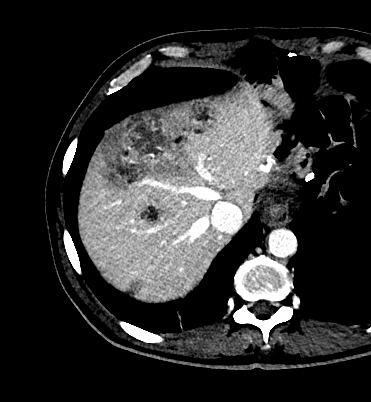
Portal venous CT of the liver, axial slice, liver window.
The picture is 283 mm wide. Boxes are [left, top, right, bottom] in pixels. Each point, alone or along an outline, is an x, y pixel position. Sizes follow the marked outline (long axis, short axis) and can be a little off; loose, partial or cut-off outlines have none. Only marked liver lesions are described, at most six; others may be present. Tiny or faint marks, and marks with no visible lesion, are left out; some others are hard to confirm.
Four marked liver lesions are seen on this slice. (1) Large hypoattenuating lesion mainly in the right lobe, at (143, 146). (2) Round hypoattenuating lesion, 16 by 14 mm, in the liver, outline 196,105 204,105 210,110 209,119 204,122 201,122 195,120 192,117 192,109. (3) Rounded hypoattenuating, poorly enhancing lesion in the right lobe, at (150, 213). It is larger on the slices above. (4) Hypoattenuating lesion, in the right lobe, posteriorly, at (135, 285). It is larger on the slices below. Lesion 1 measures about 85 HU against about 115 HU in the liver around it. It shows heterogeneous contrast enhancement, from about 55 to 115 HU.